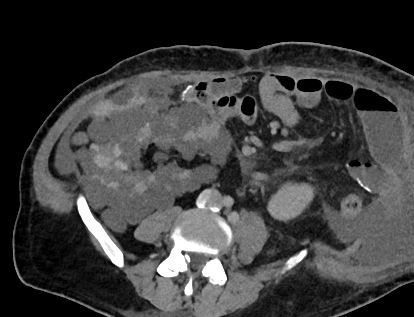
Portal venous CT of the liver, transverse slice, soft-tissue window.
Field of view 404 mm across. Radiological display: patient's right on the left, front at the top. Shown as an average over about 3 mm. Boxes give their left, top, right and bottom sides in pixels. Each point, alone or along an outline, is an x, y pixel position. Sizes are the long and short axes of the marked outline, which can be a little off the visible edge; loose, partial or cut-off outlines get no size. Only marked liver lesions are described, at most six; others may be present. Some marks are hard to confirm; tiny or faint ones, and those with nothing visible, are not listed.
On this image: Hypoattenuating focal lesion in the liver, abutting the liver capsule. This slice passes near its lower end. Its attenuation is about 15 HU; the adjacent liver is about 65 HU. It lies at (122, 97).
Summary: Hypoattenuating focal lesion in the liver.